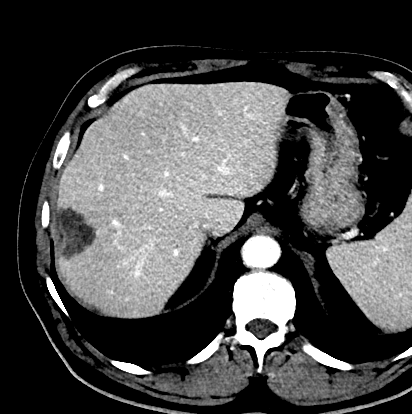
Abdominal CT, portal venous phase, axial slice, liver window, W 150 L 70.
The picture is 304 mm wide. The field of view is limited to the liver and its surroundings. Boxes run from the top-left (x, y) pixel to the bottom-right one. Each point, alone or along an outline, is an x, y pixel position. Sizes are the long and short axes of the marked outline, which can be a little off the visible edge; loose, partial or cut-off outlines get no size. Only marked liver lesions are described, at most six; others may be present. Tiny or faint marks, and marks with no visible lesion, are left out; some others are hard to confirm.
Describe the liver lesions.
A hypoattenuating, poorly enhancing mass lesion is seen in the right liver lobe. This slice passes near its upper end.
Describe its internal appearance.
It measures about 35 HU against about 95 HU in the liver around it.
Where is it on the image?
Location on the image: (73, 234).